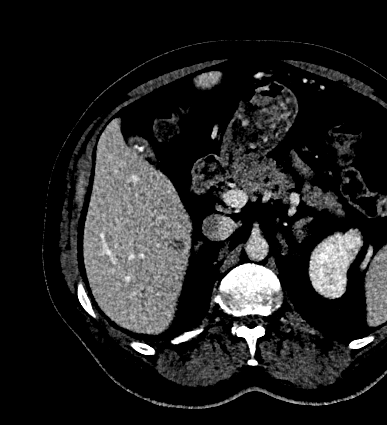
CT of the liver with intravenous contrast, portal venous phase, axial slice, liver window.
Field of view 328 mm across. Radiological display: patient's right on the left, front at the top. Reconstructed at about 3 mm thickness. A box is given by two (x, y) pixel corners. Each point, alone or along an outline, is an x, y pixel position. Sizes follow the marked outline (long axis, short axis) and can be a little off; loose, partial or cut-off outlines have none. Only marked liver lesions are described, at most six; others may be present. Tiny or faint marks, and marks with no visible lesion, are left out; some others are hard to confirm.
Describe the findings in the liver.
A hypoattenuating lesion is seen in the right liver lobe; it measures about 1.2 x 0.9 cm on this slice.
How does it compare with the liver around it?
It measures about 65 HU against about 105 HU in the liver around it.
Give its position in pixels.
Outline: (174, 240) (181, 240) (184, 243) (184, 247) (182, 249) (174, 249) (171, 246) (171, 243).